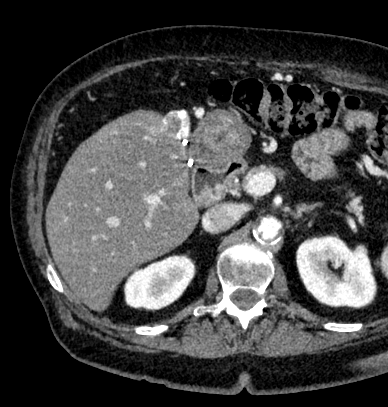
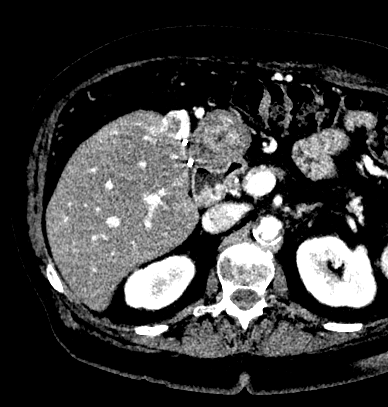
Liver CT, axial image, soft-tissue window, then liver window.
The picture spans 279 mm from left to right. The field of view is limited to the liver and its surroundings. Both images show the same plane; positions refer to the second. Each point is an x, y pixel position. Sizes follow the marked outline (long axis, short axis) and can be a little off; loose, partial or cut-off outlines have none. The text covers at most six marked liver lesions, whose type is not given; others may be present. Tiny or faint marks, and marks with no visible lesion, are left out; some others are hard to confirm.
On this image: Round hyperattenuating focal lesion in the liver, about 20 x 19 mm. It is hyperattenuating to the liver parenchyma by about 50 HU (120 versus 70 HU). It is heterogeneous. A markedly hyperattenuating focus of over 300 HU lies within it.
Summary: Round hyperattenuating focal lesion in the liver, up to 2.0 cm here.